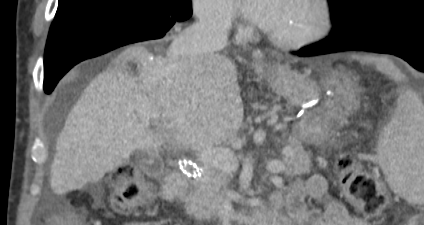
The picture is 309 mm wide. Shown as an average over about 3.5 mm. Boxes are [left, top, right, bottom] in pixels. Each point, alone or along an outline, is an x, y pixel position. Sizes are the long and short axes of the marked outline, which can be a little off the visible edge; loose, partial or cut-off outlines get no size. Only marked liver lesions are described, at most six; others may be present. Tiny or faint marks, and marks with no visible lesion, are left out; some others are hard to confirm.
CT of the upper abdomen, coronal reformat, soft-tissue window.
There is a hypoattenuating lesion in the right lobe. Position: (129, 66).